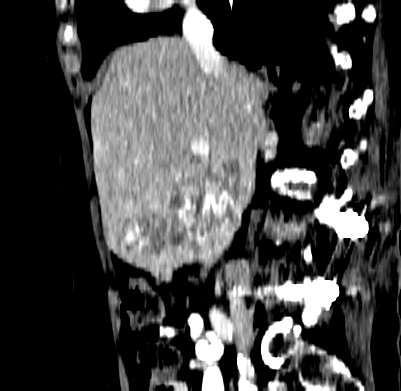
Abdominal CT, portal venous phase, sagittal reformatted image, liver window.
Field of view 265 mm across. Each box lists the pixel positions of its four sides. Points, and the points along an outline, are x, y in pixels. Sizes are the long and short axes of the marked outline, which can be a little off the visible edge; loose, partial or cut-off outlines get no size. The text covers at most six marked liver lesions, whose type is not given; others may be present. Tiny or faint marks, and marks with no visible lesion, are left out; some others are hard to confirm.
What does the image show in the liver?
There is a large mass with heterogeneous enhancement in the liver, subcapsular.
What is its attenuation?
It ranges from about 85 to 185 HU.
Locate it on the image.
Location on the image: (201, 218).